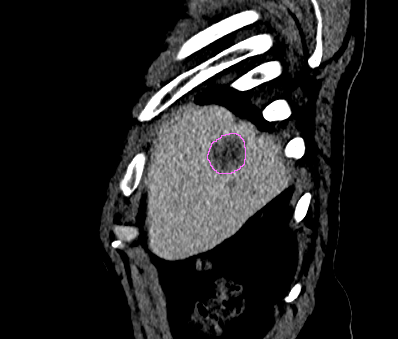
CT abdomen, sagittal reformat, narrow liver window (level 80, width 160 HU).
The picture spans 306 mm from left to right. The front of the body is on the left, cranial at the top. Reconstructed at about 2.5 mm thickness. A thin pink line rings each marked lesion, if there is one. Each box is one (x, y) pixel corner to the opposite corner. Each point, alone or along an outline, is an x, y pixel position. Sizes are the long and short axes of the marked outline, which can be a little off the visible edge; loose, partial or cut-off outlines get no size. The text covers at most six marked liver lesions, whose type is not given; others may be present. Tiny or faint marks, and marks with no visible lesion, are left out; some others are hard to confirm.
On this image: Hypoattenuating lesion in the right lobe, about 3.2 x 2.8 cm. It measures about 45 HU against about 90 HU in the liver around it.
Summary: Hypoattenuating lesion in the right lobe, 3.2 cm on this plane.